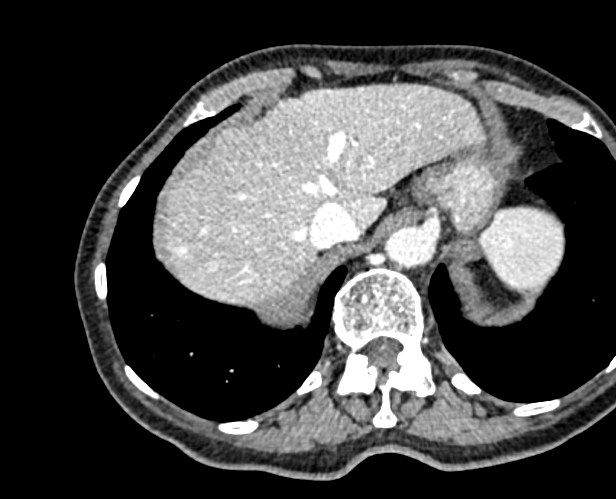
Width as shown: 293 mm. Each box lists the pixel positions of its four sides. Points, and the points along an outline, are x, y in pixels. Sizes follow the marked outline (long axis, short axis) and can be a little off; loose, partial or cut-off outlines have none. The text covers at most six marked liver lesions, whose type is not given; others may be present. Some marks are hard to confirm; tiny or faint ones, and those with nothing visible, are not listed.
CT of the upper abdomen, axial slice, abdominal window (level 40, width 400 HU).
{"findings": "There is a hyperattenuating lesion in the right lobe, measuring about 6 by 4 mm. It is too small to characterize.", "position": "left=176, top=249, right=187, bottom=256.", "impression": "Hyperattenuating lesion, 6 mm, in the right lobe."}